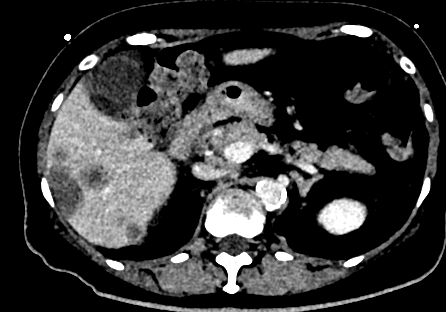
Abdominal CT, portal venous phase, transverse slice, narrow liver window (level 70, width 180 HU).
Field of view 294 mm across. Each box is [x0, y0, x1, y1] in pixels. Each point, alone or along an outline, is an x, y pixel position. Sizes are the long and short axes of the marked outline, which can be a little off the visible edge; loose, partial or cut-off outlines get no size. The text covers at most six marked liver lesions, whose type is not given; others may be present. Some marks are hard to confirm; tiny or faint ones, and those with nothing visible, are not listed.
Findings: Three marked liver lesions are seen on this slice. (1) Hypoattenuating mass lesion, 45 x 40 mm overall, in the right lobe, outline 58,148 63,149 66,152 67,158 65,164 73,172 78,171 88,161 93,161 101,164 108,174 108,181 104,186 100,188 82,188 81,202 77,209 69,215 61,212 55,193 46,177 46,171 53,162 52,154. (2) Hypoattenuating, poorly enhancing lesion in the right liver lobe, posteriorly, at (135, 231). This slice passes near its lower end. (3) Hypoattenuating lesion in the right liver lobe, at (130, 135). It is larger on the slices above. Lesion 1 is hypoattenuating to the liver parenchyma by about 50 HU (50 versus 100 HU). It is partially enhancing, ranging from about 25 to 80 HU. Its outline is notched, as when neighboring lesions touch.
Impression: Multiple liver lesions in the right lobe, up to 4.5 cm here. All are hypoattenuating to the liver.